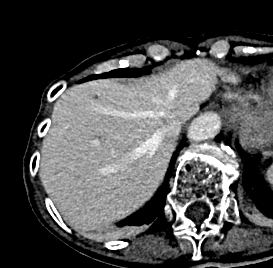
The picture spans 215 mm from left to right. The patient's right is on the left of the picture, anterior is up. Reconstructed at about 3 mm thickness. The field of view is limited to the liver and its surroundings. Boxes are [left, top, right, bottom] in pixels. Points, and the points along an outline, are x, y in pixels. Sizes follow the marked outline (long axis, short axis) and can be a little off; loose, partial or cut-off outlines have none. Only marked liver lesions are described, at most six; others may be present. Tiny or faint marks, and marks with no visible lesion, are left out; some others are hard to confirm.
CT abdomen with intravenous contrast, portal venous phase, axial image, liver window.
- Findings: A hypoattenuating lesion is seen in the right lobe; it measures about 4 mm on this slice. It is too small to characterize.
- Position: [93, 95, 98, 99].
- Impression: Hypoattenuating lesion, 4 mm, in the right lobe.